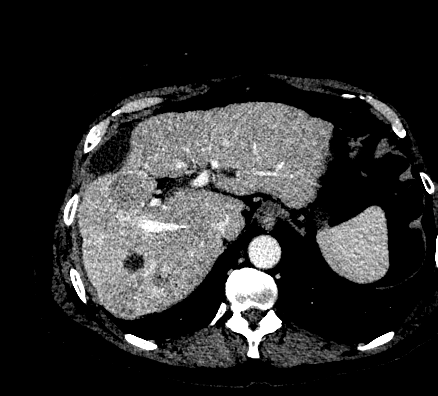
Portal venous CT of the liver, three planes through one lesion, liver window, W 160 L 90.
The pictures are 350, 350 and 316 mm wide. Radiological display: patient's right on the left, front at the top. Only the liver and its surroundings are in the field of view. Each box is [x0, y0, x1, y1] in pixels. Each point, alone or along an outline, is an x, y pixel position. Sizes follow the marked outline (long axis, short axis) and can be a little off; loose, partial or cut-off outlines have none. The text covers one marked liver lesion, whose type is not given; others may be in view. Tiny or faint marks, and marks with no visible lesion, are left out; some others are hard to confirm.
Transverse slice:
Rounded faintly hypoattenuating lesion in the right liver lobe, about 2.9 x 2.8 cm. It measures about 90 HU against about 105 HU in the liver around it. Its bounding box is [109, 174, 144, 208].
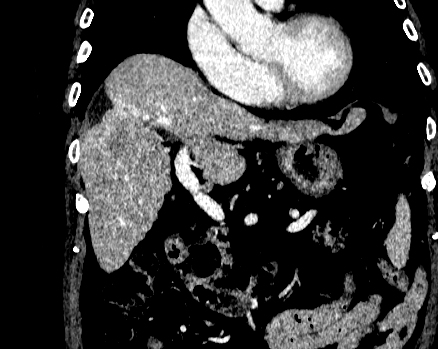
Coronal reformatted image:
Location on the image: (128, 134).
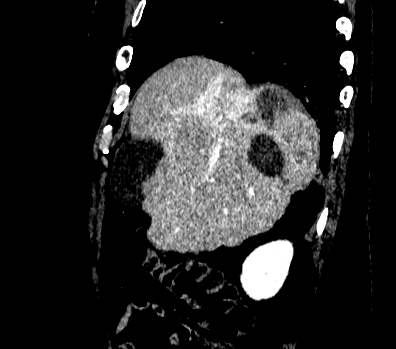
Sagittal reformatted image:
Position: (192, 135).
Summary: Rounded faintly hypoattenuating lesion in the right liver lobe.